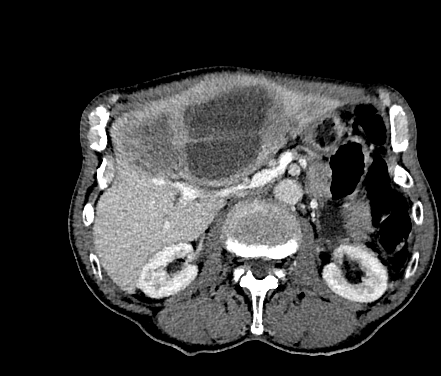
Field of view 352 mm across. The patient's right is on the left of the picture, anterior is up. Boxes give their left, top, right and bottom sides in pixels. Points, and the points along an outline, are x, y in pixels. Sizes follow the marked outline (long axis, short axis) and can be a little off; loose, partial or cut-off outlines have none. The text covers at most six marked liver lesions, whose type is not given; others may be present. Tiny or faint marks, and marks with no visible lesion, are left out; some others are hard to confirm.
Portal venous CT of the liver, axial slice, narrow liver window (level 70, width 180 HU).
Large hypoattenuating, poorly enhancing mass in the liver. It measures about 45 HU against about 85 HU in the liver around it. It lies at (217, 139).